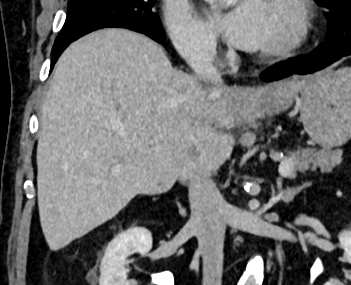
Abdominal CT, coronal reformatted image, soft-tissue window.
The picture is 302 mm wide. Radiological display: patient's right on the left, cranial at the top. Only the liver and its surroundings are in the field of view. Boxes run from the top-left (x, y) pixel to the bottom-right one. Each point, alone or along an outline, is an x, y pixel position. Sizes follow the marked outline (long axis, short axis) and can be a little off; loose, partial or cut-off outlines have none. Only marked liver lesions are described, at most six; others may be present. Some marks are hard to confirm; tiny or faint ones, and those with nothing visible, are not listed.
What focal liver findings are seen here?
Two focal liver lesions are marked on this plane. (1) Lobulated hypoattenuating mass lesion, in the left liver lobe, at (267, 102). Only its margin lies in this plane. (2) 14 by 12 mm round hypoattenuating lesion in the liver, within (187, 145) to (200, 160).
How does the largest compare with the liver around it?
Lesion 1's attenuation is about 65 HU; the adjacent liver is about 110 HU. It may consist of adjoining lesions.